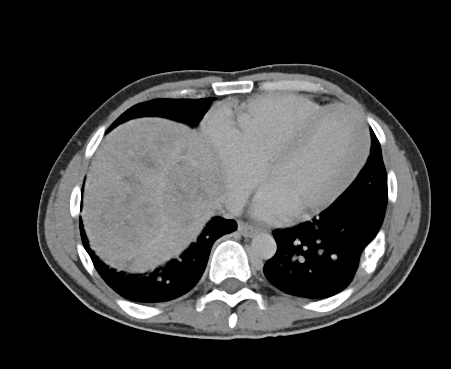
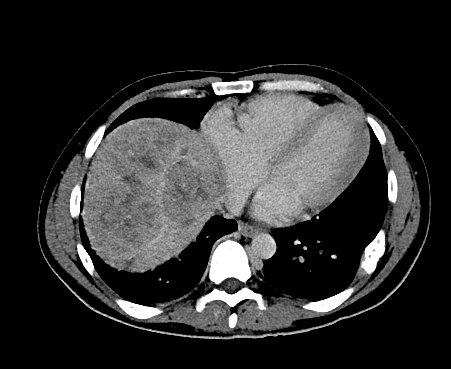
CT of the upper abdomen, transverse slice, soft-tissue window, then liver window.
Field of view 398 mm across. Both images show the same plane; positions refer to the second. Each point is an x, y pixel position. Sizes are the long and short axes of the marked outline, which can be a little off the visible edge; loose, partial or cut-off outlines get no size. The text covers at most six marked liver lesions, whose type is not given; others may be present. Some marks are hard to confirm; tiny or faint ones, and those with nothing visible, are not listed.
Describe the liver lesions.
This slice shows a slightly hypoattenuating mass in the liver, about 133 by 103 mm.
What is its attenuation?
It measures about 65 HU against about 80 HU in the liver around it.